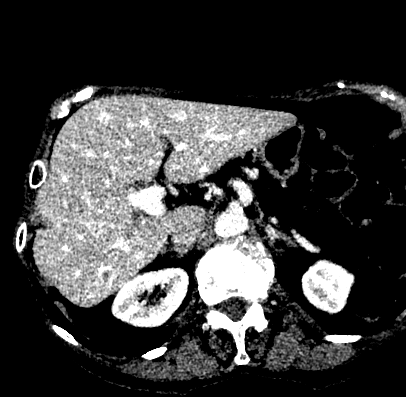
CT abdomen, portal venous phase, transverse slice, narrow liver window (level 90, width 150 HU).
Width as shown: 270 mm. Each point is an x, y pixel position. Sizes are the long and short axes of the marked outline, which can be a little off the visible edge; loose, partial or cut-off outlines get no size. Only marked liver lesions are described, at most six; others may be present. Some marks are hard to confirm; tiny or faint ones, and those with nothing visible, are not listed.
A hypoattenuating lesion is seen in the right hepatic lobe, posteriorly. Position: (105, 273).